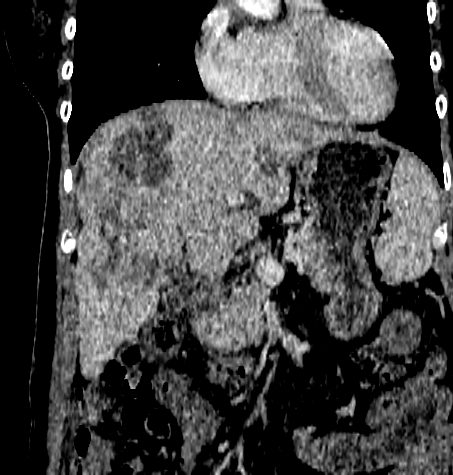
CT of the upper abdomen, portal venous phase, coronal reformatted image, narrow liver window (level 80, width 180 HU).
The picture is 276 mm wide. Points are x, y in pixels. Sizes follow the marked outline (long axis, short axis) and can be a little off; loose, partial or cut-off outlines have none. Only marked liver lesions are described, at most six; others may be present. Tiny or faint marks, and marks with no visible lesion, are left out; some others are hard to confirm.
- Findings: Two focal liver lesions are marked on this plane. (1) Large hypoattenuating mass in the right hepatic lobe, at (142, 155). (2) Hypoattenuating focal lesion, in the liver, at (271, 164).
- Appearance: Lesion 1 is hypoattenuating to the liver parenchyma by about 35 HU (55 versus 90 HU). It enhances only in part, measuring from about 25 to 95 HU. It may consist of adjoining lesions.
- Impression: Multiple liver lesions.